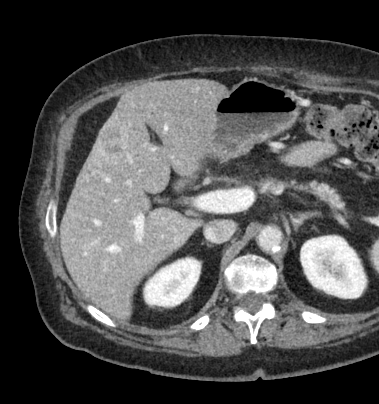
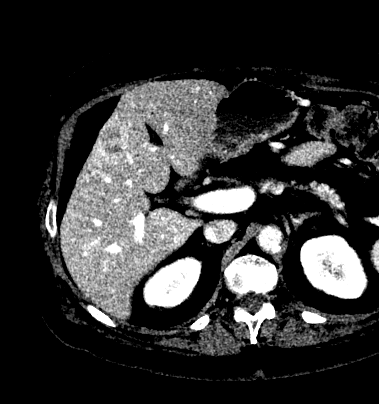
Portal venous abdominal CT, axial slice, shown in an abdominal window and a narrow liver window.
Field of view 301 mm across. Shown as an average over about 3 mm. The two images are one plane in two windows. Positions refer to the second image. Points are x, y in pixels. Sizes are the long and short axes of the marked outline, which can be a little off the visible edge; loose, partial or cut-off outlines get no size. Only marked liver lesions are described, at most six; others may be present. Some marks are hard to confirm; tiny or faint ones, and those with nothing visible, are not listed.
FINDINGS: This slice shows a hypoattenuating lesion in the right lobe, anteriorly. This slice passes near its upper end. Its attenuation is about 85 HU; the adjacent liver is about 115 HU. It lies at (111, 137).
Summary: Hypoattenuating lesion in the right lobe.